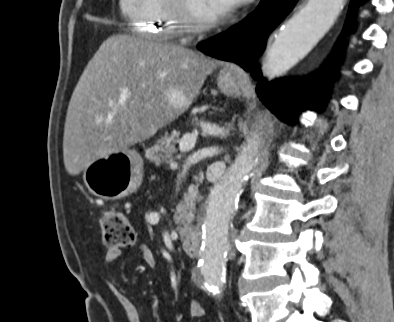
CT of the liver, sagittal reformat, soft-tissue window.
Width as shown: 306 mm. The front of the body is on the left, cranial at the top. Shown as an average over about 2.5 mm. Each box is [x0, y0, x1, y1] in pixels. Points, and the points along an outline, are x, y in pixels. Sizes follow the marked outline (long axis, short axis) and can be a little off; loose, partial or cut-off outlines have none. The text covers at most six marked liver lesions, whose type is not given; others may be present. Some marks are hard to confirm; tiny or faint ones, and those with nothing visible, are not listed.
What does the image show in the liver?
There is a hyperattenuating lesion in the left liver lobe, measuring about 18 by 14 mm.
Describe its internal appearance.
It measures about 125 HU against about 50 HU in the liver around it.
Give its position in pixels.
It lies within [167, 89, 187, 107].